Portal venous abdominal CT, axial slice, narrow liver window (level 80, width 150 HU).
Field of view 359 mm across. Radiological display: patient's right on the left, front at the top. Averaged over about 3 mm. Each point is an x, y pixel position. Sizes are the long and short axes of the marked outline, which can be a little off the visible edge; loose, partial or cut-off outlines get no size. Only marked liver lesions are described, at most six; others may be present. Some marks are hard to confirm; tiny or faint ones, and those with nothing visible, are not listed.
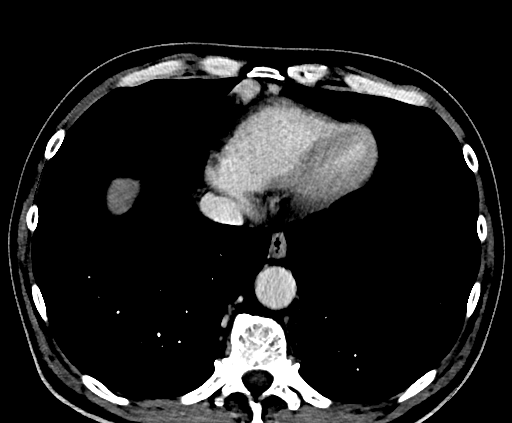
This slice shows a hypoattenuating lesion in the right hepatic lobe. This slice passes near its upper end. Location on the image: (122, 189).